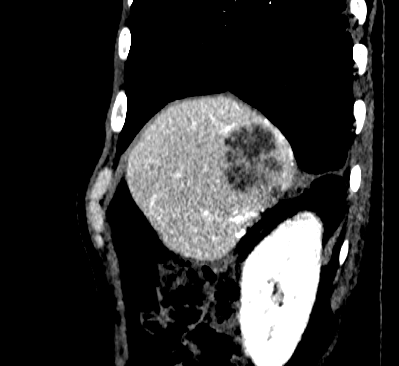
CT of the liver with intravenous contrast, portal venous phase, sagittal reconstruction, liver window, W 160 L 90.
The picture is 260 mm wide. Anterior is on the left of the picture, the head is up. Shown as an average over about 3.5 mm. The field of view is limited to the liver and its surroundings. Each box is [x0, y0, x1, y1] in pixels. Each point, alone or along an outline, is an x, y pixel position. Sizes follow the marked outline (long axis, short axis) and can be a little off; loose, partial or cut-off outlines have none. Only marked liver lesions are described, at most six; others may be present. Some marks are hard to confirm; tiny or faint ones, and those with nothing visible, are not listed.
Description: This plane shows a hypoattenuating mass in the right liver lobe, posteriorly, about 53 by 36 mm. Its attenuation is about 65 HU; the adjacent liver is about 115 HU. It shows heterogeneous contrast enhancement, from about 40 to 100 HU. It lies within [226, 124, 281, 201].
Impression: Hypoattenuating mass in the right liver lobe, 5.3 cm on this plane.